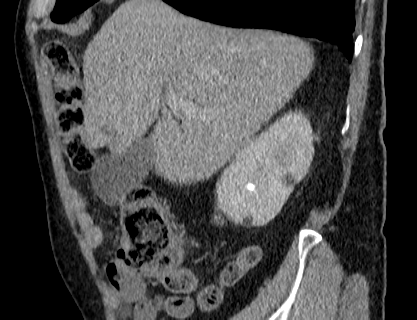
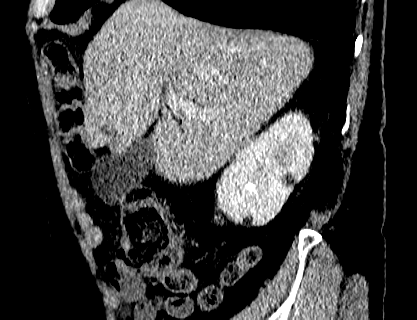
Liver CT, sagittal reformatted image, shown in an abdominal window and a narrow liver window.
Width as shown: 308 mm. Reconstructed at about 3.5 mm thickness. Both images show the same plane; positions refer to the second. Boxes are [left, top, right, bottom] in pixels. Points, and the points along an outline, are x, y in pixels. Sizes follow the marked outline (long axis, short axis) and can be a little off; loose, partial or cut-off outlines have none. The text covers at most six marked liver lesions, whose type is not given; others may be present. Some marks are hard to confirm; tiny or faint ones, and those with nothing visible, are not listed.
{"findings": "A hypoattenuating lesion is seen in the liver.", "appearance": "It measures about 40 HU against about 70 HU in the liver around it.", "position": "(112, 134).", "impression": "Hypoattenuating lesion in the liver."}